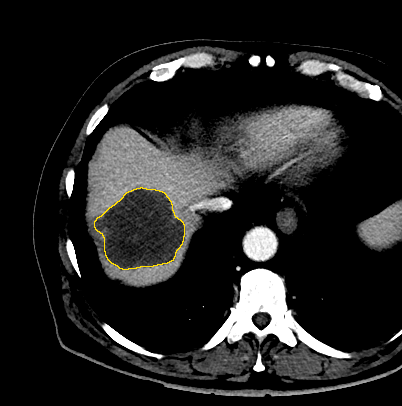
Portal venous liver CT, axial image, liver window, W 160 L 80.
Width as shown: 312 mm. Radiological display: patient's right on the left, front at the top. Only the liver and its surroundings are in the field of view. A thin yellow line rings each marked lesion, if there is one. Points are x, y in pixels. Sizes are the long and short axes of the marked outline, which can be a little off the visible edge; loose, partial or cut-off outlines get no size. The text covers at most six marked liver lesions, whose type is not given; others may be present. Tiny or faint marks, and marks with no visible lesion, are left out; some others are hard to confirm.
FINDINGS: Round hypoattenuating mass lesion in the right hepatic lobe, about 70 x 62 mm. It measures about 25 HU against about 90 HU in the liver around it. Its margin is well defined.
Impression: Round hypoattenuating mass lesion in the right hepatic lobe, 7.0 cm on this slice.